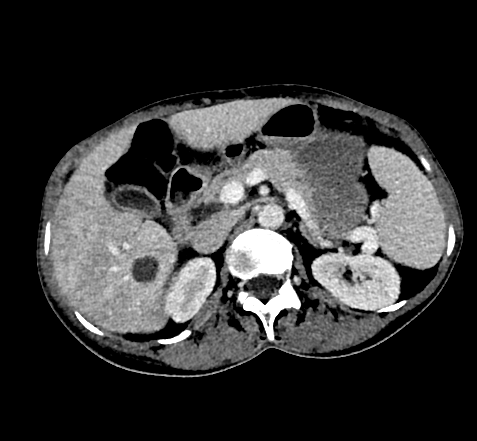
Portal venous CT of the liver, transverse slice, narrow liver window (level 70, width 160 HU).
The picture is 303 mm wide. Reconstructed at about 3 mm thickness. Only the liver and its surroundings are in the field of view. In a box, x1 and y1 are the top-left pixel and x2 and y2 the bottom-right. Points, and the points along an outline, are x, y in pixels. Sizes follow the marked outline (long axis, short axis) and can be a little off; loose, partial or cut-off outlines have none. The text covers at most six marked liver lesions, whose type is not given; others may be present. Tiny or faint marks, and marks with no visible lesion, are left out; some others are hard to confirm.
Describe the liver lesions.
This slice shows a rounded hypoattenuating focal lesion in the right liver lobe, about 1.8 x 1.7 cm.
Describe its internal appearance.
It is hypoattenuating to the liver parenchyma by about 65 HU (30 versus 95 HU). It is well circumscribed.
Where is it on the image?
It lies within x1=132 y1=257 x2=157 y2=282.